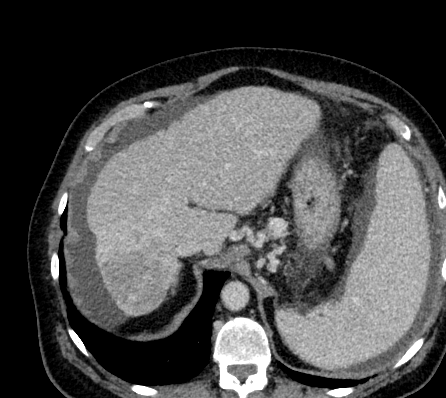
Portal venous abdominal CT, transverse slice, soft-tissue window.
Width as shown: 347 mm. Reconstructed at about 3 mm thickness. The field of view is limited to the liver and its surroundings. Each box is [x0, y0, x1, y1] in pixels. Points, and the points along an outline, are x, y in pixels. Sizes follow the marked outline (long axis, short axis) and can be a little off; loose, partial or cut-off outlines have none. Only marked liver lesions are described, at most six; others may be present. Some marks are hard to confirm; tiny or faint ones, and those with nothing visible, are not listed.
Description: A round hypoattenuating lesion is seen in the right hepatic lobe, posteriorly; it measures about 5.6 x 5.3 cm on this slice. It is hypoattenuating to the liver parenchyma by about 30 HU (85 versus 115 HU). Outline: 149,238 156,238 162,241 165,252 163,261 171,273 171,280 166,286 163,296 157,302 149,306 130,305 124,302 117,295 115,289 109,287 106,282 102,266 116,252 137,248 141,242.
IMPRESSION: Round hypoattenuating lesion, 5.6 cm, in the right hepatic lobe.